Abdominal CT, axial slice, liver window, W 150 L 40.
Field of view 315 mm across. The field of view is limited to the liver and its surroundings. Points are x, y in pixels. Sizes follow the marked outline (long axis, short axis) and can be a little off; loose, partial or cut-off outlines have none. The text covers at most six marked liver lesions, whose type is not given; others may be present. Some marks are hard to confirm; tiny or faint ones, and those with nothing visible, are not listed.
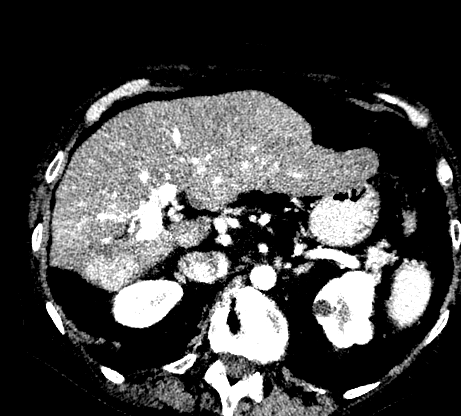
Description: This slice shows an ovoid hyperattenuating mass lesion in the right hepatic lobe, posteriorly, about 36 x 20 mm. It measures about 90 HU against about 55 HU in the liver around it.
IMPRESSION: Ovoid hyperattenuating mass lesion in the right hepatic lobe, up to 3.6 cm here.